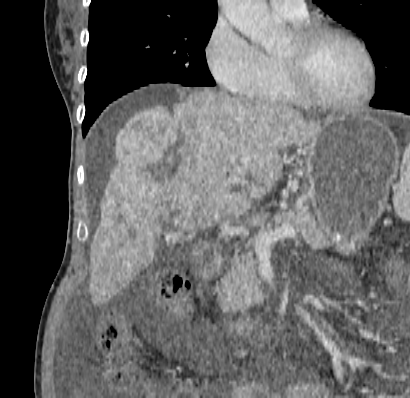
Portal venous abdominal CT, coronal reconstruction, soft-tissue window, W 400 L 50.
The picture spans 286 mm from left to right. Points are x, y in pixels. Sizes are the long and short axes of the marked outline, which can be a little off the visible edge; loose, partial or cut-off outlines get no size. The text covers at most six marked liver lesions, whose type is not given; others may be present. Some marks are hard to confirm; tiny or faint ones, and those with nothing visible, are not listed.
Description: This plane shows at least three marked areas that join into one lesion outside it. (1a) Large lobulated heterogeneously enhancing part in the liver, at (172, 132). (1b) Hypoattenuating part, 8 x 6 mm, in the right hepatic lobe, at (131, 233). (1c) 6 x 4 mm hypoattenuating part in the right lobe, at (121, 219). Part 1a enhances only in part, measuring from about 30 to 130 HU. It could be a cluster of lesions or two adjacent lesions that have merged.